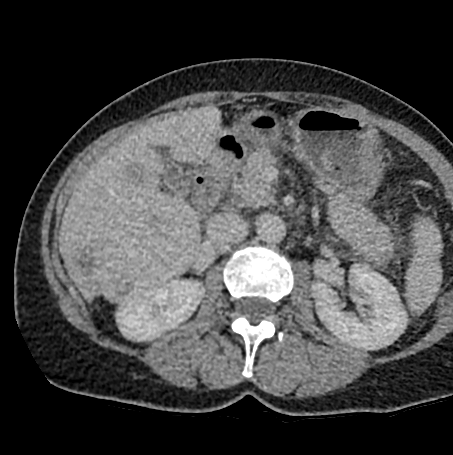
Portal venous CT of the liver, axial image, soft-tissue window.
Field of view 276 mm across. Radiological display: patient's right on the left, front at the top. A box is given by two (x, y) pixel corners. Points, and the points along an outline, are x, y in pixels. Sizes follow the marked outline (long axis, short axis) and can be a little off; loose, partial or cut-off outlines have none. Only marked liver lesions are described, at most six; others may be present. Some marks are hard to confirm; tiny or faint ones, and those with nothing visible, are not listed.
On this image: This slice shows at least two marked areas that join into one lesion outside it. (1a) Rounded hypoattenuating, poorly enhancing part in the right liver lobe, at (85, 261). It is larger on the slices above. (1b) Hypoattenuating part in the right liver lobe, at (135, 174). This slice passes near its lower end. Part 1a's attenuation is about 45 HU; the adjacent liver is about 85 HU.